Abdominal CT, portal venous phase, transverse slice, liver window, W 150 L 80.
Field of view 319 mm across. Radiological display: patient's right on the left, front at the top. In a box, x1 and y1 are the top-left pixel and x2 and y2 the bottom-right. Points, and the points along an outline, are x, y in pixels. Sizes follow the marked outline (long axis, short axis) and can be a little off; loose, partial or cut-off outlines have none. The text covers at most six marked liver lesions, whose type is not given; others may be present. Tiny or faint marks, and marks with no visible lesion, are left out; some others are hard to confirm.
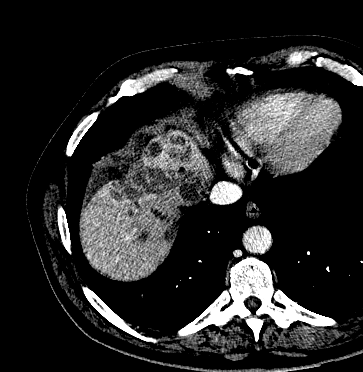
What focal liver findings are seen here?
Four marked liver lesions are seen on this slice. (1) Large hypoattenuating lesion mainly in the right lobe, at (137, 179). (2) Hypoattenuating lesion, 11 by 9 mm, in the right liver lobe, within x1=137 y1=231 x2=148 y2=242. (3) Hypoattenuating focal lesion in the right lobe, at (161, 213). (4) Hypoattenuating lesion, 9 mm, in the right liver lobe, within x1=164 y1=230 x2=173 y2=238. Lesion 4 is too small to characterize.
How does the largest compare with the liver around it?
Lesion 1 measures about 50 HU against about 85 HU in the liver around it. It is partially enhancing, ranging from about 15 to 80 HU. Its outline is notched, as when neighboring lesions touch.